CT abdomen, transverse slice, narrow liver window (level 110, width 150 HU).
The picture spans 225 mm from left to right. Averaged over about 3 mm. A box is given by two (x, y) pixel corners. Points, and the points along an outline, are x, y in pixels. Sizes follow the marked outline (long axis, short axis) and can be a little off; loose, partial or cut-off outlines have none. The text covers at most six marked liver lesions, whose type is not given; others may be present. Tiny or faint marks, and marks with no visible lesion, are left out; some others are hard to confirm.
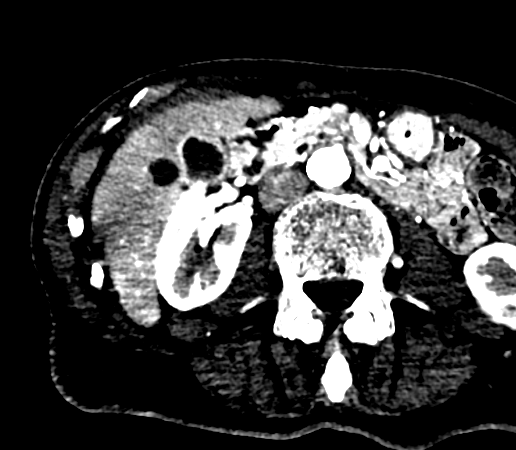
FINDINGS: There is a rounded hypoattenuating lesion in the right hepatic lobe, measuring about 1.3 x 1.2 cm. Its margin is well defined. It lies within (150, 160)-(178, 185).
Summary: Rounded hypoattenuating lesion in the right hepatic lobe, 1.3 cm on this slice.